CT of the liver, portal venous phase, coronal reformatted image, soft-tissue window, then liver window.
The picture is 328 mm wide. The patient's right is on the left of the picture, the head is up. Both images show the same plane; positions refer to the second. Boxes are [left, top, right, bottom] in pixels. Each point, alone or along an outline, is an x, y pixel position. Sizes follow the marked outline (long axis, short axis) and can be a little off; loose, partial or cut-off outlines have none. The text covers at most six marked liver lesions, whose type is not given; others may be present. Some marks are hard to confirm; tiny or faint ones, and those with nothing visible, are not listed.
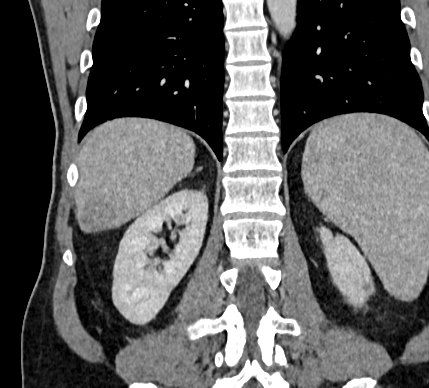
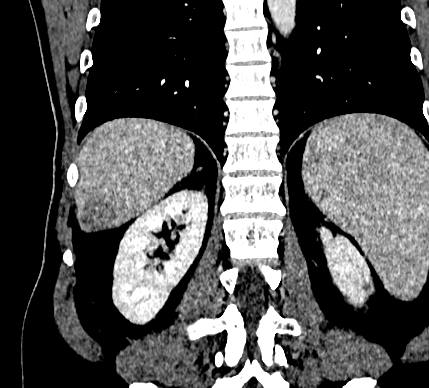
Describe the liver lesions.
This plane shows a rounded hypoattenuating focal lesion in the right lobe, subcapsular, about 2.8 x 2.5 cm.
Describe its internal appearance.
It is hypoattenuating to the liver parenchyma by about 20 HU (60 versus 80 HU).
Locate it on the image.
Its bounding box is [79, 196, 115, 229].